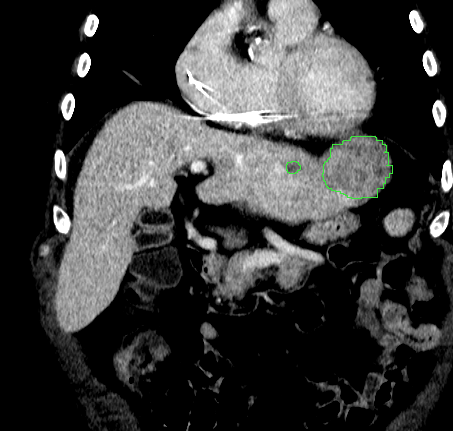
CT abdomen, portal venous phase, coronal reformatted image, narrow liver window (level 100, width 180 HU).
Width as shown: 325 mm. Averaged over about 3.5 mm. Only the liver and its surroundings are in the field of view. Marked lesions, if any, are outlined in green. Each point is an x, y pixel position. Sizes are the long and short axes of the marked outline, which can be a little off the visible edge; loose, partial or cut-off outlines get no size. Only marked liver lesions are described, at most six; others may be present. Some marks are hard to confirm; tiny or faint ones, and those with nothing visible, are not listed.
Description: This plane shows two marked liver lesions. (1) Hypoattenuating mass lesion, 5.0 x 4.5 cm, in the left lobe, abutting the liver capsule, at (357, 168). (2) Hypoattenuating lesion, 0.9 cm, in the left liver lobe, at (292, 167). Lesion 2 is too small to characterize. Lesion 1 is hypoattenuating to the liver parenchyma by about 25 HU (100 versus 125 HU).
Impression: Two liver lesions in the left lobe, the largest 5.0 cm on this plane.